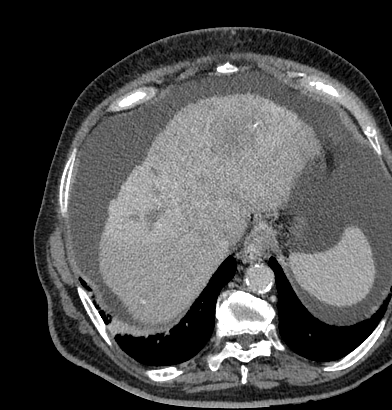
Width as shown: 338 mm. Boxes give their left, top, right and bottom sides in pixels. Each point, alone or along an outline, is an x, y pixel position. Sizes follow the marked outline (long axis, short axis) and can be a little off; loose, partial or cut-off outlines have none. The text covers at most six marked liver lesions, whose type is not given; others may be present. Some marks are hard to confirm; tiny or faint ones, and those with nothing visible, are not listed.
CT abdomen, portal venous phase, transverse slice, soft-tissue window.
FINDINGS: This slice shows at least two marked liver lesions. (1) Hypoattenuating mass lesion in the left liver lobe, at (232, 135). (2) Hypoattenuating, poorly enhancing lesion in the right liver lobe, at (151, 217). Lesion 1 is hypoattenuating to the liver parenchyma by about 20 HU (70 versus 90 HU).
Impression: Multiple liver lesions in both lobes.